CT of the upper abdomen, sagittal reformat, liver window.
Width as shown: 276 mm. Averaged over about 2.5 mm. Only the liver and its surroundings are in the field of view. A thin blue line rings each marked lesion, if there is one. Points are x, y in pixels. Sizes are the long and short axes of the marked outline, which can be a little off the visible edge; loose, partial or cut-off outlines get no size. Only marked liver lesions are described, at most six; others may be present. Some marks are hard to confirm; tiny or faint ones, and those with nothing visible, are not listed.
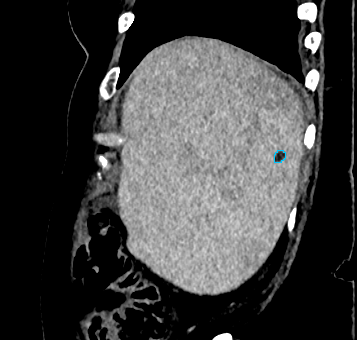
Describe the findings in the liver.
Oval hypoattenuating lesion in the right lobe, toward the back, about 10 by 7 mm.
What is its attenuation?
It measures about 10 HU against about 95 HU in the liver around it. It is well defined.